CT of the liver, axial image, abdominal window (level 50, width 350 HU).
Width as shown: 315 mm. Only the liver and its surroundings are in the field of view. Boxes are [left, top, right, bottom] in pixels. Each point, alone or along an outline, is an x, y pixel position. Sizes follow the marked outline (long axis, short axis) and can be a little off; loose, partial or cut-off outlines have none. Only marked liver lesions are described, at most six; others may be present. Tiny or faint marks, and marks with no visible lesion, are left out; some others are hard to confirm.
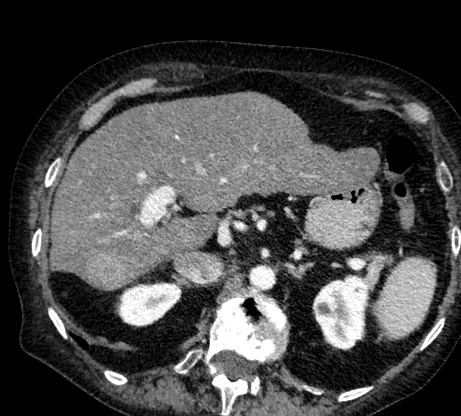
Hyperattenuating mass lesion in the right hepatic lobe, posteriorly. It is hyperattenuating to the liver parenchyma by about 30 HU (85 versus 55 HU). Position: (106, 270).